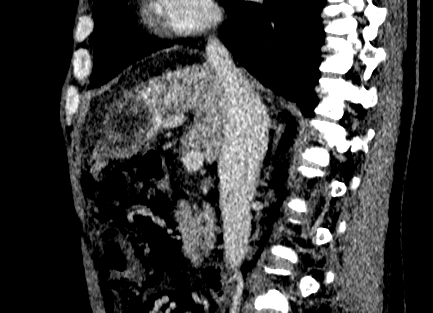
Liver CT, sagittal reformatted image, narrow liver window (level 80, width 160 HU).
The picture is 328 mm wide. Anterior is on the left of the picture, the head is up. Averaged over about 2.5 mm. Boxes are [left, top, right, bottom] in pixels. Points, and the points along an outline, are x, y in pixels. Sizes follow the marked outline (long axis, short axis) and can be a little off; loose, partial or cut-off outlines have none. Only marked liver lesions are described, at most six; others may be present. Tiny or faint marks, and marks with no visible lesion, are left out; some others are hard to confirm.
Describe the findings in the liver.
Hypoattenuating mass in the left liver lobe, about 40 x 31 mm.
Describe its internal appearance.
It is hypoattenuating to the liver parenchyma by about 35 HU (35 versus 70 HU).
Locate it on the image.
Outline: 126,95 135,95 143,100 149,111 149,120 144,130 140,133 133,143 129,145 119,145 116,143 116,137 113,134 108,123 109,111 116,100 121,96.